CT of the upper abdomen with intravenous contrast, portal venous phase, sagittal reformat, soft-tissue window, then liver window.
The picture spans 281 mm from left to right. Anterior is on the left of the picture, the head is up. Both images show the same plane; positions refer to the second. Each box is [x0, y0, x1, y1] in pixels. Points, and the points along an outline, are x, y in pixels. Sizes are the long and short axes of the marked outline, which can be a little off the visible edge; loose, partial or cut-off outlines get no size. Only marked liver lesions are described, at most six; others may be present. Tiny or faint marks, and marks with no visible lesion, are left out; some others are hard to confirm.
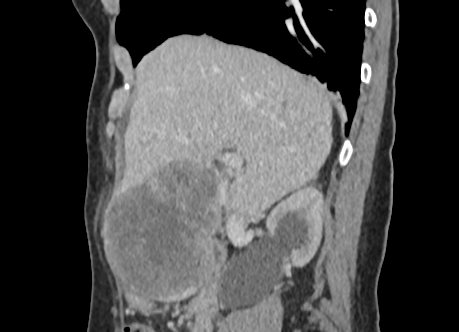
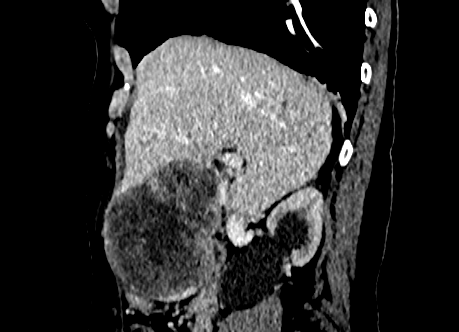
- Findings: Poorly enhancing, hypoattenuating lesion in the liver, about 92 x 70 mm.
- Appearance: It is hypoattenuating to the liver parenchyma by about 50 HU (40 versus 90 HU).
- Position: Its bounding box is [106, 160, 220, 298].
- Impression: Poorly enhancing, hypoattenuating lesion, 9.2 cm, in the liver.